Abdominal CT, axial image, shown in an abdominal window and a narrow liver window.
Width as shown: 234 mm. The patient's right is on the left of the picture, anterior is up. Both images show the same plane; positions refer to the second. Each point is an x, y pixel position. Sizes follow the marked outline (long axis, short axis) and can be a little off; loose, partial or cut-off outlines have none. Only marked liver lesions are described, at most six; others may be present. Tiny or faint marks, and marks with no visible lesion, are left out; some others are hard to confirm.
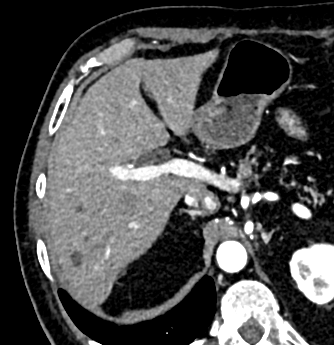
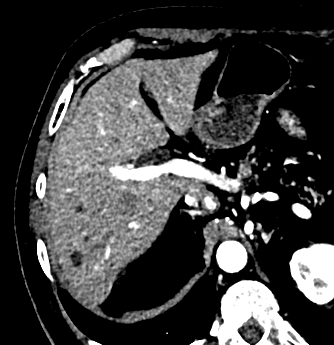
- Findings: This slice shows at least two marked liver lesions. (1) Hypoattenuating lesion, 11 by 9 mm, in the right hepatic lobe, toward the back, at (76, 257). (2) 4 mm hypoattenuating lesion in the right lobe, posteriorly, at (86, 238). Lesion 2 is too small to characterize.
- Appearance: Lesion 1's attenuation is about 15 HU; the adjacent liver is about 85 HU. It is well defined.
- Impression: Multiple liver lesions in the right lobe, up to 1.1 cm here.